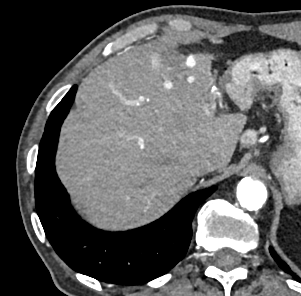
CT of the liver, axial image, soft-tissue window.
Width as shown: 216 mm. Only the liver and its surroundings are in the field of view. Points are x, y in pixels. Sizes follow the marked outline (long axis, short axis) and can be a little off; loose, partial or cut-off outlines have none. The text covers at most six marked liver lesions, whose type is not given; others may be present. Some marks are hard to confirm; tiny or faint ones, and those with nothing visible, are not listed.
Three marked liver lesions are seen on this slice. (1) 9 mm markedly hyperattenuating lesion in the left hepatic lobe, subcapsular, at (190, 60). (2) 8 mm hyperattenuating focal lesion in the liver, at (167, 84). (3) 8 mm hyperattenuating lesion in the left lobe, at (190, 79). At this size, all are too small to characterize.